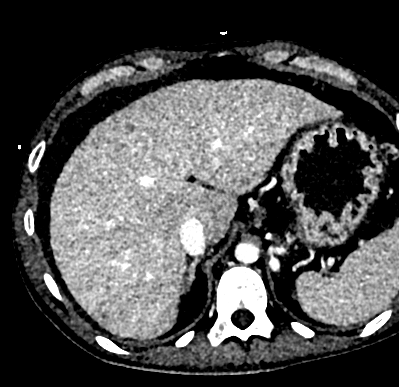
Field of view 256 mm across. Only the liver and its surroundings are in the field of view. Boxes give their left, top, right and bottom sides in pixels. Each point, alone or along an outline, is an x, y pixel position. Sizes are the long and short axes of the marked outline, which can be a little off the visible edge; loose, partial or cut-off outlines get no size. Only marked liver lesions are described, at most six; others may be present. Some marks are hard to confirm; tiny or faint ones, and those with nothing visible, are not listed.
Portal venous CT of the liver, transverse slice, narrow liver window (level 100, width 150 HU).
On this image: Hypoattenuating focal lesion in the liver, about 0.6 cm. At this size it is too small to characterize. Position: left=126, top=124, right=133, bottom=131.
Summary: Hypoattenuating focal lesion, 6 mm, in the liver.